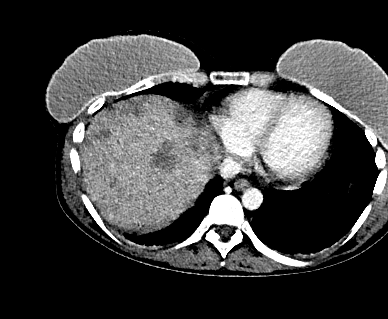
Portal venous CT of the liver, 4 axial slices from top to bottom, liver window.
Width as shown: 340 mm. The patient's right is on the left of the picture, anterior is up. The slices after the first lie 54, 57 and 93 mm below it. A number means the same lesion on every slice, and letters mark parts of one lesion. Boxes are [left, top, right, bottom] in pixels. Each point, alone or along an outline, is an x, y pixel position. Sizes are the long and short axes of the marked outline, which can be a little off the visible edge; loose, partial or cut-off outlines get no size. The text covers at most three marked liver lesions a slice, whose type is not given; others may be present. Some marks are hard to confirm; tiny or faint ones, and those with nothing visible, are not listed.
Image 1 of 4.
This slice shows at least four marked liver lesions. (1) Hypoattenuating focal lesion, 28 by 24 mm, mainly in the right lobe, within [151, 141, 180, 172]. (2) Ovoid hypoattenuating, poorly enhancing lesion, in the liver, at (182, 117). This slice passes near its upper end. (3) Hypoattenuating lesion, 13 by 8 mm, in the right hepatic lobe, within [96, 129, 109, 138]. Lesion 1's attenuation is about 60 HU; the adjacent liver is about 85 HU.
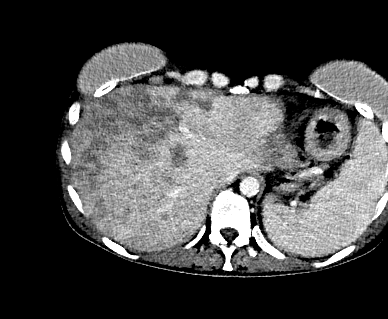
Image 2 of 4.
This slice shows at least two marked liver lesions. (2) Large hypoattenuating lesion mainly in the right lobe, at (150, 119). (4) 21 by 15 mm hypoattenuating lesion in the liver, within [169, 143, 186, 166]. Lesion 2's attenuation is about 65 HU; the adjacent liver is about 85 HU. It may consist of adjoining lesions.
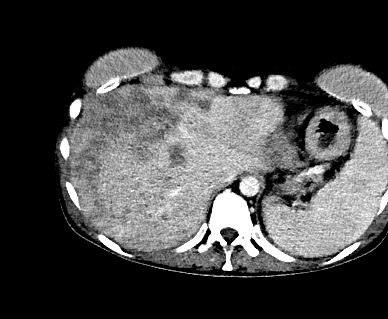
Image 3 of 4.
This slice shows at least two marked liver lesions. (2) Large hypoattenuating mass lesion, mostly in the right hepatic lobe, at (148, 118). (4) 20 by 16 mm poorly enhancing, hypoattenuating lesion in the liver, within [168, 143, 185, 165]. Lesion 2 is hypoattenuating to the liver parenchyma by about 20 HU (65 versus 85 HU). Its outline is notched, as when neighboring lesions touch.
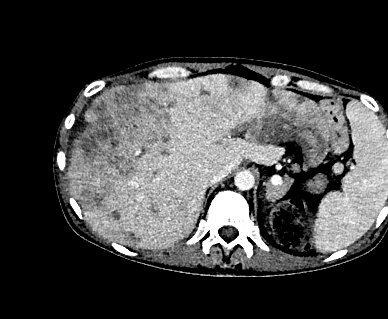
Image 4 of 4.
There are nine marked areas on this slice; they are parts of seven liver lesions. (2a) Large mildly hypoattenuating part, mainly in the right lobe, at (128, 114). (5) Hypoattenuating, poorly enhancing mass lesion in the left lobe, at (276, 128). (2b) Hypoattenuating part in the right liver lobe, at (93, 198). Part 2a is hypoattenuating to the liver parenchyma by about 15 HU (70 versus 85 HU). Its outline is notched, as when neighboring lesions touch.
IMPRESSION: The scan holds more than 15 marked liver lesions in both lobes.